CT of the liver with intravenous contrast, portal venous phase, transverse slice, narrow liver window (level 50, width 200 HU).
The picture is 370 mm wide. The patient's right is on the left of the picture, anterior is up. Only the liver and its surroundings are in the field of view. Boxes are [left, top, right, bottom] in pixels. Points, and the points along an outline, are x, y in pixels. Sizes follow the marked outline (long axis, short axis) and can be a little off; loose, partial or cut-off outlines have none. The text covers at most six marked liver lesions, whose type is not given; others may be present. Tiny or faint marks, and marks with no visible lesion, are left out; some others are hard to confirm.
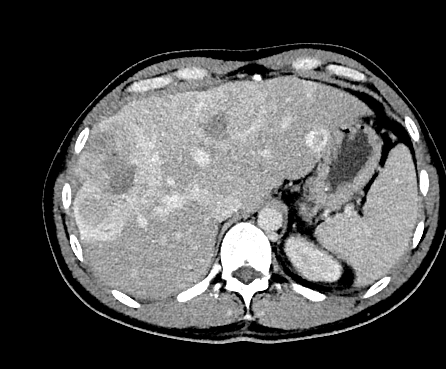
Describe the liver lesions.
Three marked liver lesions are seen on this slice. (1) Large almost isoattenuating lesion, in the right liver lobe, at (116, 176). (2) Lesion with heterogeneous contrast enhancement, mainly in the left lobe, at (231, 117). (3) 20 by 17 mm rounded hyperattenuating focal lesion in the left hepatic lobe, within [305, 131, 328, 151].
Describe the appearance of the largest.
Lesion 1 measures about 85 HU against about 80 HU in the liver around it.